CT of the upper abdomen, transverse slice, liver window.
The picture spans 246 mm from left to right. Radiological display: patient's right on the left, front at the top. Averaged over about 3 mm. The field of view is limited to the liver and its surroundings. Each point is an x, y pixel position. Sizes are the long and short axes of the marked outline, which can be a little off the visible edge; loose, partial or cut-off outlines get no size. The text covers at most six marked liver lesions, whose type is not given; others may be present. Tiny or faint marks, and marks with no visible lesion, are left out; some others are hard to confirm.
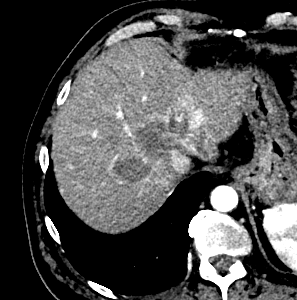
Findings: One marked liver lesion appears as three separate parts on this slice. (1a) Hypoattenuating part, 44 x 26 mm, in the liver, at (156, 137). (1b) Hypoattenuating part, 31 x 22 mm, in the right liver lobe, at (132, 169). (1c) Hypoattenuating part in the liver, at (198, 142). Part 1a measures about 50 HU against about 85 HU in the liver around it.